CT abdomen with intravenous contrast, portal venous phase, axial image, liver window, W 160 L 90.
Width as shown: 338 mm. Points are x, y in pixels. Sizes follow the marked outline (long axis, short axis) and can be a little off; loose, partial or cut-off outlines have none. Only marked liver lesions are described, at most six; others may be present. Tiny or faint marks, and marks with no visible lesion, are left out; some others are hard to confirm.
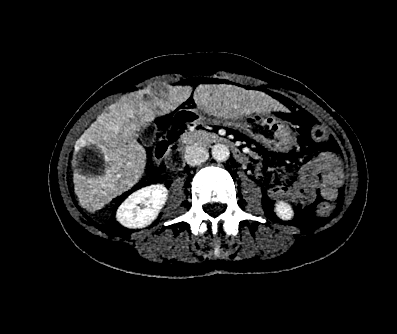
- Findings: This slice shows two marked liver lesions. (1) Rounded hypoattenuating, poorly enhancing lesion, 3.0 x 2.7 cm, in the right hepatic lobe, at (89, 161). (2) Hypoattenuating lesion, in the liver, at (160, 89).
- Appearance: Lesion 1 is hypoattenuating to the liver parenchyma by about 65 HU (40 versus 105 HU).
- Impression: Multiple liver lesions.